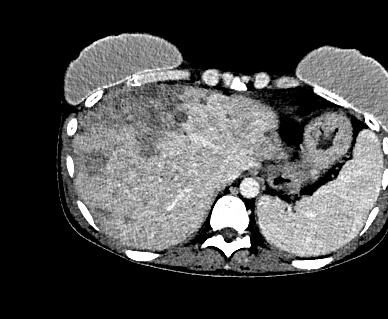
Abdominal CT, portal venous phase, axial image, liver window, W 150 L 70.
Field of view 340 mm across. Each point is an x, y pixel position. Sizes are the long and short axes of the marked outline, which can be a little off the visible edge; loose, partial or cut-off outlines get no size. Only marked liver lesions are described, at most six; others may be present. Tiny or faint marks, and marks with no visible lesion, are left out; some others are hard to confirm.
Description: This slice shows three marked areas that join into one lesion outside it. (1a) Large lobulated hypoattenuating part, in the liver, at (153, 113). (1b) Round hypoattenuating part, 25 x 21 mm, in the right liver lobe, at (94, 162). (1c) Ovoid hypoattenuating part, 12 x 7 mm, in the right liver lobe, at (101, 212). Part 1a is hypoattenuating to the liver parenchyma by about 30 HU (60 versus 90 HU). It could be a cluster of lesions or two adjacent lesions that have merged.